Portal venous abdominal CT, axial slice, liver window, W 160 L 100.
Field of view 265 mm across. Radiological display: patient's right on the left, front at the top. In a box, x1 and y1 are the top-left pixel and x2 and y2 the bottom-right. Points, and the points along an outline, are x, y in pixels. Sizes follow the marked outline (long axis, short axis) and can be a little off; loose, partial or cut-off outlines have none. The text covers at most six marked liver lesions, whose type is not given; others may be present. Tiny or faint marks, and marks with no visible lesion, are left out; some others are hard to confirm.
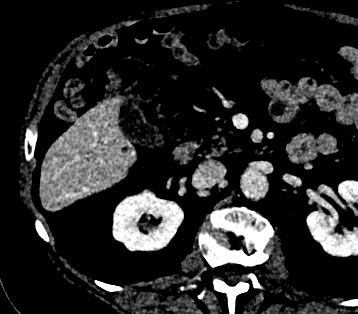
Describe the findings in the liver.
A hypoattenuating lesion is seen in the right lobe; it measures about 6 mm on this slice. It is too small to characterize.
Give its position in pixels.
Its bounding box is x1=122 y1=146 x2=128 y2=152.